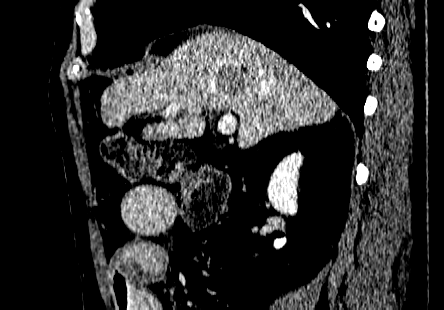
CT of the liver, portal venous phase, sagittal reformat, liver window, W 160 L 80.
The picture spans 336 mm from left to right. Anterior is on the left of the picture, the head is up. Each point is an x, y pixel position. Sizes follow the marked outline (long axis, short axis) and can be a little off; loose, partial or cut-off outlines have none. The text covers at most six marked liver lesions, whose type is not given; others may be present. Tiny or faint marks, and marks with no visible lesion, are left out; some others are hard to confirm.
This plane shows a hypoattenuating focal lesion in the liver, about 25 by 24 mm. Its attenuation is about 75 HU; the adjacent liver is about 100 HU.